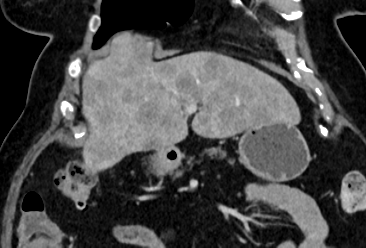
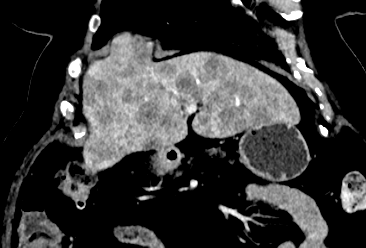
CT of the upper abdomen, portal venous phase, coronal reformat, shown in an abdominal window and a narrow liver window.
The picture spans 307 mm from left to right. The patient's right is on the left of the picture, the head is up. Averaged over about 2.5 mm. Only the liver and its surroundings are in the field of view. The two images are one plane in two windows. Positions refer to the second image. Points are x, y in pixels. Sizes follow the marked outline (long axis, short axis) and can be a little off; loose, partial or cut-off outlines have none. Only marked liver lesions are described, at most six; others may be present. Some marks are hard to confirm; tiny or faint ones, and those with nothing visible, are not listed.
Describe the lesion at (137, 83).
Large mass with heterogeneous contrast enhancement in the liver. It may consist of adjoining lesions.
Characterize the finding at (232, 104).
Large lobulated slightly hypoattenuating lesion in the left lobe. It is hypoattenuating to the liver parenchyma by about 15 HU (85 versus 100 HU). It may consist of adjoining lesions.
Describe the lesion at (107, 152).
Slightly hypoattenuating lesion in the liver, subcapsular, about 25 x 17 mm. Its attenuation is about 85 HU; the adjacent liver is about 100 HU.